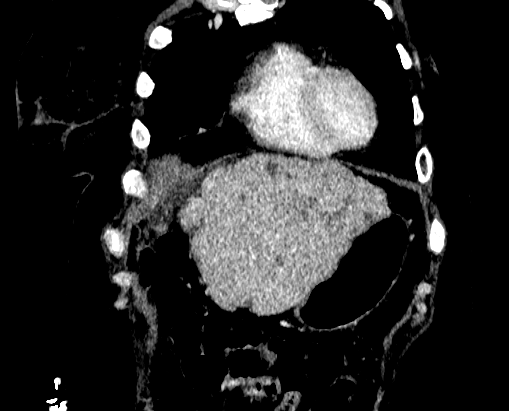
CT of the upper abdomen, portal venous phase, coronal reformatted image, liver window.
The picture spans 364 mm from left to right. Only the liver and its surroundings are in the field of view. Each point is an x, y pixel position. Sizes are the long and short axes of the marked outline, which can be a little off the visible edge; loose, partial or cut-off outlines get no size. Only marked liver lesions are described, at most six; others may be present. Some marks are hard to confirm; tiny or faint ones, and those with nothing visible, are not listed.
Description: This plane shows an oval hypoattenuating lesion in the left liver lobe, about 1.4 x 1.0 cm. It is hypoattenuating to the liver parenchyma by about 55 HU (40 versus 95 HU). It is well defined. It lies at (273, 168).
Impression: Oval hypoattenuating lesion in the left liver lobe, up to 1.4 cm here.